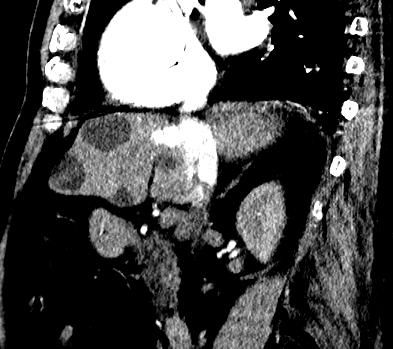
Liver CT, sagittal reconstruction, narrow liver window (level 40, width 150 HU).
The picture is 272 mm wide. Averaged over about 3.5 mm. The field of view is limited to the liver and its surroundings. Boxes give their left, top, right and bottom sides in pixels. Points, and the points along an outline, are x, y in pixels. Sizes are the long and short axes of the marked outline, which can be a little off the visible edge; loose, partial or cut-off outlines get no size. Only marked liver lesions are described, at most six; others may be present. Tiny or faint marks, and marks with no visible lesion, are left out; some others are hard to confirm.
Findings: This plane shows four marked areas, which belong to two liver lesions. (1a) Ovoid hypoattenuating part, 34 by 25 mm, in the liver, subcapsular, outline (106, 116) (117, 116) (120, 119) (127, 121) (129, 124) (129, 132) (127, 139) (121, 141) (117, 148) (103, 151) (94, 145) (88, 144) (83, 138) (82, 132) (85, 128) (85, 123) (88, 121) (96, 121) (99, 117). (1b) 26 by 23 mm hypoattenuating part mostly in the left hepatic lobe, outline (65, 155) (72, 155) (74, 164) (82, 172) (82, 181) (77, 190) (74, 191) (64, 190) (63, 188) (55, 186) (53, 182) (50, 181) (51, 176) (54, 176) (57, 172) (57, 163) (60, 163) (61, 159) (64, 158). (1c) 15 by 13 mm hypoattenuating part in the liver, outline (119, 188) (125, 188) (132, 198) (132, 203) (128, 206) (118, 206) (112, 200) (113, 195). (2) Rounded hypoattenuating lesion, 13 by 11 mm, in the liver, outline (162, 155) (171, 156) (174, 161) (173, 167) (168, 168) (167, 170) (163, 170) (162, 168) (158, 167) (157, 161) (159, 156). Part 1a is hypoattenuating to the liver parenchyma by about 35 HU (10 versus 45 HU).
IMPRESSION: Multiple liver lesions, up to 3.4 cm here. All are hypoattenuating to the liver.